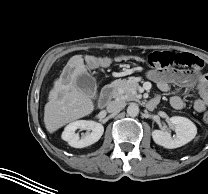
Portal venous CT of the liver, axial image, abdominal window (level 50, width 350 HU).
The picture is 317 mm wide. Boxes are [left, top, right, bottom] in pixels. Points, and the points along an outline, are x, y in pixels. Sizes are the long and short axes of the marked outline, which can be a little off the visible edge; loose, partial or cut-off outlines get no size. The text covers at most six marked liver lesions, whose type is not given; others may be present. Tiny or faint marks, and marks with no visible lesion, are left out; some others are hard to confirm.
- Findings: This slice shows at least two marked liver lesions. (1) Ovoid poorly enhancing, hypoattenuating mass lesion, 31 x 19 mm, in the right liver lobe, within [61, 66, 74, 84]. (2) Oval hypoattenuating lesion in the right lobe, at (60, 95). It is larger on the slices below.
- Appearance: Lesion 1's attenuation is about 60 HU; the adjacent liver is about 95 HU.
- Impression: Multiple liver lesions in the right lobe, up to 3.1 cm here.